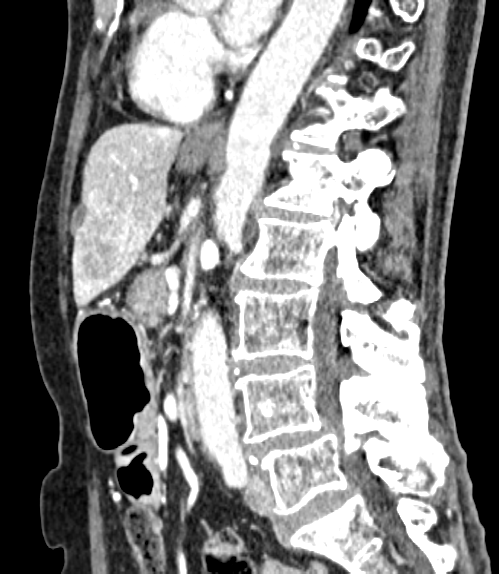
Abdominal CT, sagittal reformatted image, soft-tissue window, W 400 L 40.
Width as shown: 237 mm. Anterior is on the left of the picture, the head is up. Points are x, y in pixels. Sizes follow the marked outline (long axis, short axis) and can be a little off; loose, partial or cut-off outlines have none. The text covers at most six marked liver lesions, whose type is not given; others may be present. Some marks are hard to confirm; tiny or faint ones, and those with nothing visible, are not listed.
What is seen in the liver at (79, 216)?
Hypoattenuating lesion in the left liver lobe, subcapsular, about 1.3 x 0.6 cm.
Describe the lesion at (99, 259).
Hypoattenuating lesion in the left hepatic lobe, about 3.3 x 2.0 cm. It is hypoattenuating to the liver parenchyma by about 35 HU (145 versus 180 HU). It is heterogeneous, ranging from about 110 to 180 HU.